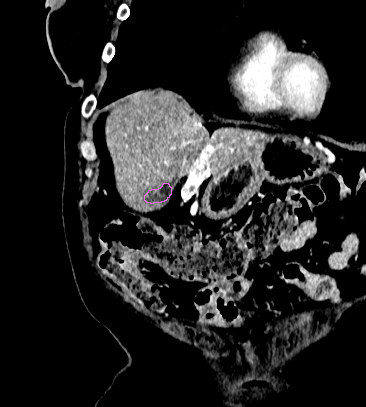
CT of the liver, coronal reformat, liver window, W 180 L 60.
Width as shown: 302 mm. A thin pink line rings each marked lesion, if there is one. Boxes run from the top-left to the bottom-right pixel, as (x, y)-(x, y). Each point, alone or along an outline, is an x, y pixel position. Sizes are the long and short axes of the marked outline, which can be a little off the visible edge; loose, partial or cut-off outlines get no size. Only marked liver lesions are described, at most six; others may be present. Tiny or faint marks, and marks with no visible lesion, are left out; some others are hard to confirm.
Description: This plane shows a hypoattenuating lesion in the liver, subcapsular, about 23 x 11 mm. Its attenuation is about 30 HU; the adjacent liver is about 70 HU.
IMPRESSION: Hypoattenuating lesion in the liver, up to 2.3 cm here.